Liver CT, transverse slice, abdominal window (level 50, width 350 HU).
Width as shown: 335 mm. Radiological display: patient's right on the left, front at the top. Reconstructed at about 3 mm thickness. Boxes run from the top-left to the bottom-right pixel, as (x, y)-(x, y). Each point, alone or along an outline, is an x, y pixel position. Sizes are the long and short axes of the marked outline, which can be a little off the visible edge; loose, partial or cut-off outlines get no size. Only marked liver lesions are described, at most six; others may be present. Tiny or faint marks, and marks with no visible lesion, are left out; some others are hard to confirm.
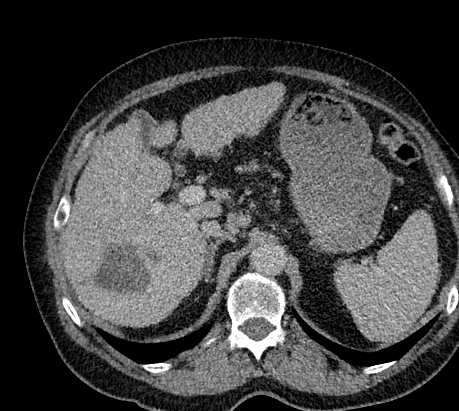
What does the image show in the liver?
There is a hypoattenuating mass in the right hepatic lobe, posteriorly, measuring about 5.0 x 3.9 cm.
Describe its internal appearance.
Its attenuation is about 25 HU; the adjacent liver is about 80 HU.
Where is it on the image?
Its bounding box is (93, 244)-(157, 293).